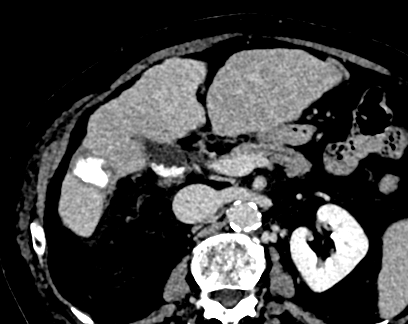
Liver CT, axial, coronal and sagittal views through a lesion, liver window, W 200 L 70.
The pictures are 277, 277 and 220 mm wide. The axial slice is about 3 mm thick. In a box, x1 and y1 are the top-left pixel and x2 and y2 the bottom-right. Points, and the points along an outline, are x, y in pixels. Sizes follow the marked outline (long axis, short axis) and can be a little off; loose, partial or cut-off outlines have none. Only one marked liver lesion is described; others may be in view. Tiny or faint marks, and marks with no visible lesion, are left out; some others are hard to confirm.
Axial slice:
Ovoid heterogeneous mass lesion in the right liver lobe, subcapsular, about 3.5 x 2.5 cm. It contains markedly hyperattenuating material (over 500 HU) at (97, 176). It lies within x1=68 y1=150 x2=113 y2=193.
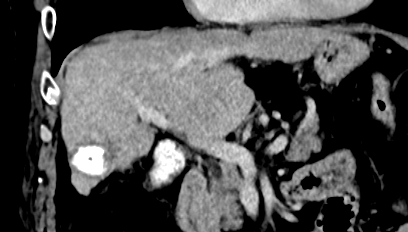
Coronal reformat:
3.1 x 2.7 cm. Position: x1=68 y1=143 x2=112 y2=177.
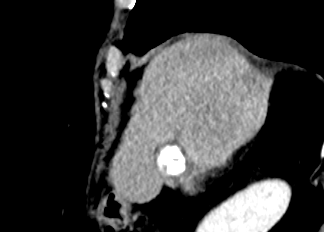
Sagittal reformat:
It lies at (173, 161).
Impression: Ovoid heterogeneous mass lesion in the right liver lobe.